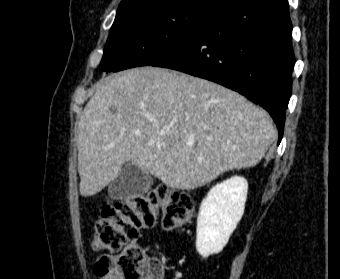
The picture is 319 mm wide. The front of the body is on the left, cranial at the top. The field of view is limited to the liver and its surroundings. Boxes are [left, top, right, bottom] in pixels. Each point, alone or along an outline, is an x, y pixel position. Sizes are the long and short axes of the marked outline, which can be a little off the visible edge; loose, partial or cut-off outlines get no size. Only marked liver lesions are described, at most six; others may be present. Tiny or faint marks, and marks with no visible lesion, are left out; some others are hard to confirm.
Liver CT with intravenous contrast, portal venous phase, sagittal reformat, soft-tissue window.
Hypoattenuating lesion in the liver, about 9 mm. Location on the image: [109, 105, 117, 113].